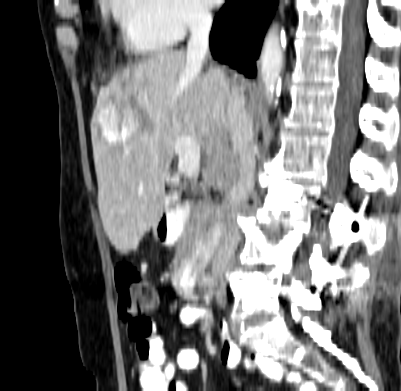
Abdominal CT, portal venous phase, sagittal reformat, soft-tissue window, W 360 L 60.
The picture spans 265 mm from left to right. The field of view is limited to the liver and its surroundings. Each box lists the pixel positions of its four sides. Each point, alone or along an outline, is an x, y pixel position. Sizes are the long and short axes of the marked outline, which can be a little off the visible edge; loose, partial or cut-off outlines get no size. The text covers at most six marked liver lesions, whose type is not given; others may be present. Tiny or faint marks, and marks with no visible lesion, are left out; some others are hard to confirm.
- Findings: Lobulated mass lesion with heterogeneous contrast enhancement in the left lobe.
- Appearance: Its values run from about 75 to 225 HU. It could be a cluster of lesions or two adjacent lesions that have merged.
- Position: (122, 118).
- Impression: Lobulated mass lesion with heterogeneous contrast enhancement in the left lobe on this plane.